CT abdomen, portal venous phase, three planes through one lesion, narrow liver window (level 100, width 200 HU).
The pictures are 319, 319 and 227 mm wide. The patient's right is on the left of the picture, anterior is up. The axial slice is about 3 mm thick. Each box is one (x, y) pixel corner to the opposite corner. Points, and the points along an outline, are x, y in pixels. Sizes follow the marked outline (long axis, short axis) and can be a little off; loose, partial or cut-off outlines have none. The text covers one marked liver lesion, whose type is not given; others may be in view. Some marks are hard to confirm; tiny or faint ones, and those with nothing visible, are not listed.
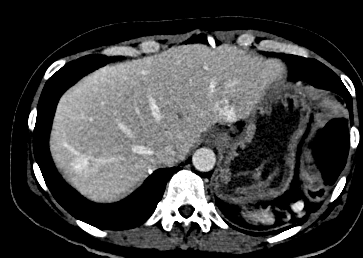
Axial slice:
There is a rounded hyperattenuating lesion in the right hepatic lobe, measuring about 18 by 16 mm. It is hyperattenuating to the liver parenchyma by about 30 HU (155 versus 125 HU). Outline: 75,159 86,159 90,165 89,172 84,175 77,175 72,173 72,162.
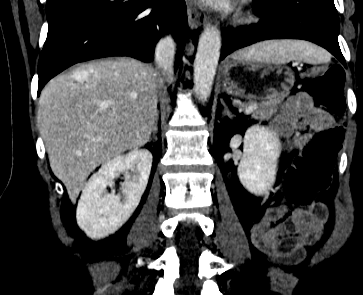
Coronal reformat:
13 by 9 mm. Outline: 80,72 88,73 88,78 86,81 79,81 74,77 74,74.
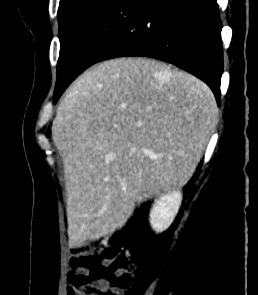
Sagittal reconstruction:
It lies at (165, 76).
Conclusion: Rounded hyperattenuating lesion in the right hepatic lobe.